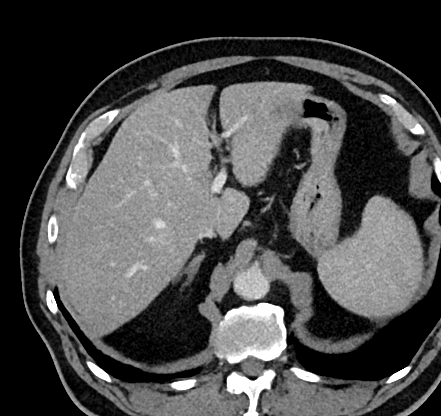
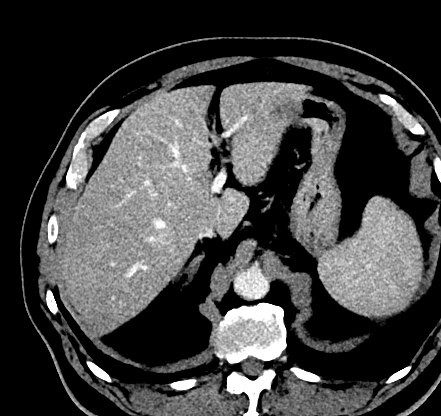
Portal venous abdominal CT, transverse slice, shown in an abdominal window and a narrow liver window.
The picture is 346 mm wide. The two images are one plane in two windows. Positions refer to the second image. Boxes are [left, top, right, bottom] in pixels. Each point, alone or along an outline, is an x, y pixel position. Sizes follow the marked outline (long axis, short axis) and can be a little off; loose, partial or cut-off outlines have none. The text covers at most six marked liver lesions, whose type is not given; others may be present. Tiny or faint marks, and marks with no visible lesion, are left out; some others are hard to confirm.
Description: Hypoattenuating lesion in the left hepatic lobe. Its attenuation is about 50 HU; the adjacent liver is about 80 HU. It lies at (283, 112).
Impression: Hypoattenuating lesion in the left hepatic lobe.